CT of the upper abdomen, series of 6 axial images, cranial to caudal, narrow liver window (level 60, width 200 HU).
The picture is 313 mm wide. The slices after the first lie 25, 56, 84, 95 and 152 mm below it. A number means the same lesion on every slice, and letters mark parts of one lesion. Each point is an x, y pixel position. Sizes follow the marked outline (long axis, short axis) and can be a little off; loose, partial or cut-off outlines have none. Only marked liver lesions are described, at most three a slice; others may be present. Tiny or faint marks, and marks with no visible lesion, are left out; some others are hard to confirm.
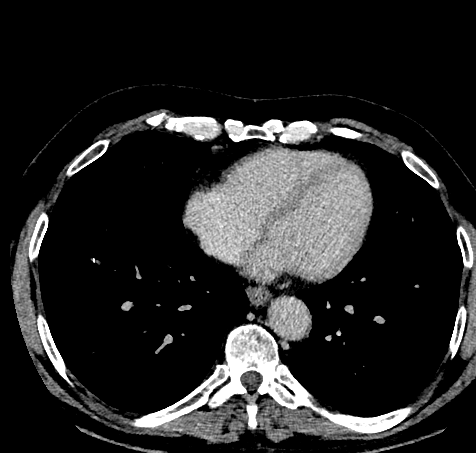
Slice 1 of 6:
No marked lesion here.
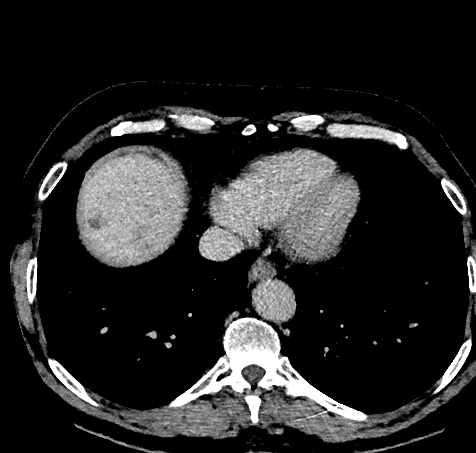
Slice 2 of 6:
(1) Hypoattenuating lesion in the right hepatic lobe, about 1.2 x 1.0 cm. It is hypoattenuating to the liver parenchyma by about 40 HU (55 versus 95 HU). Position: (97, 221).
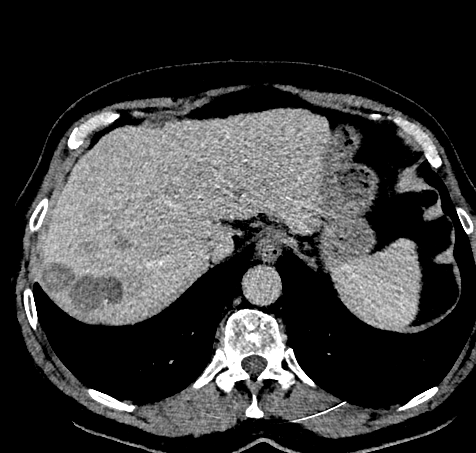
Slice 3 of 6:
At least two marked liver lesions are seen on this slice. (2) Lobulated hypoattenuating mass, 5.6 x 2.4 cm overall, in the right liver lobe, posteriorly, at (87, 294). (3) Hypoattenuating focal lesion in the right hepatic lobe, at (121, 242). This slice passes near its upper end. Lesion 2 is hypoattenuating to the liver parenchyma by about 35 HU (50 versus 85 HU). It may consist of adjoining lesions.
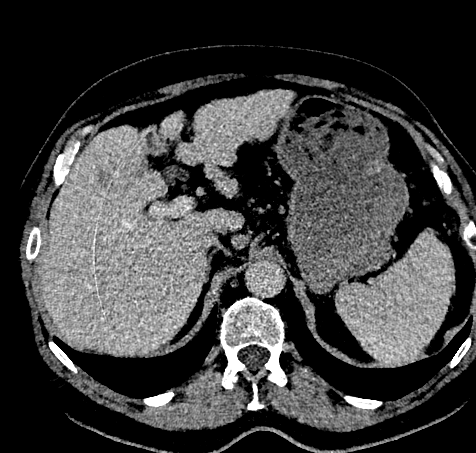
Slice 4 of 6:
(4) A heterogeneous mass is seen mainly in the right lobe. It lies at (108, 175).
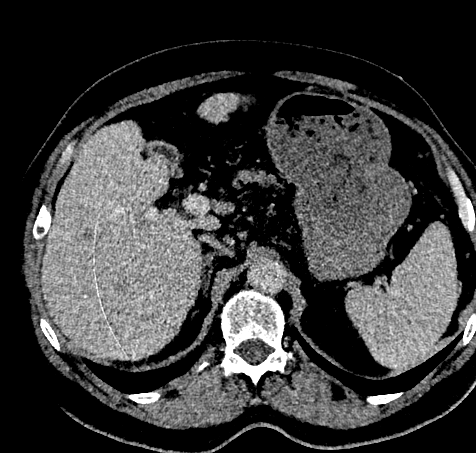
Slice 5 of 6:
(5) There is a hypoattenuating lesion in the right hepatic lobe, measuring about 0.6 cm. It is too small to characterize. Position: (87, 235).
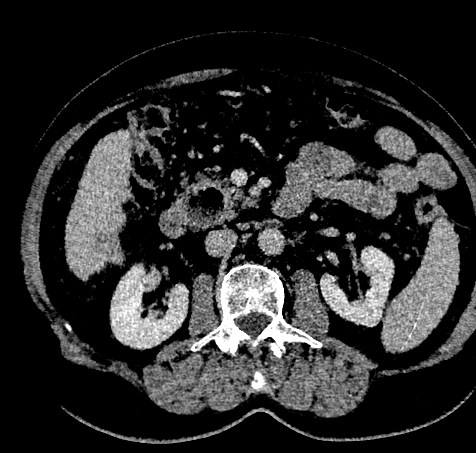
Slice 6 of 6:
(6) A round mildly hypoattenuating lesion is seen in the right hepatic lobe; it measures about 1.7 x 1.5 cm on this slice. It is hypoattenuating to the liver parenchyma by about 15 HU (65 versus 80 HU). Location on the image: (102, 243).
IMPRESSION: These slices show six marked liver lesions in the right lobe. The largest has a longest axial diameter of 56 mm over all slices, spans 26 mm from top to bottom and holds about 17 mL.